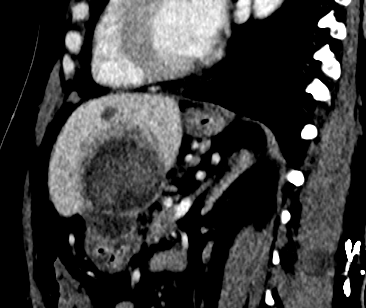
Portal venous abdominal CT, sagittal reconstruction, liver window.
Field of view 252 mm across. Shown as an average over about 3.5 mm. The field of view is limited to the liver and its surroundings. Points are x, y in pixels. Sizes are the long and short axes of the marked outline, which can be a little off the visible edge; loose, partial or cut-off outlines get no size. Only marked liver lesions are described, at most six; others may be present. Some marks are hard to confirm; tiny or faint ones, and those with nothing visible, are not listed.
- Findings: One marked liver lesion appears as two separate parts on this plane. (1a) Poorly enhancing, hypoattenuating part, 63 by 61 mm, in the left liver lobe, at (116, 174). (1b) Hypoattenuating part, in the left lobe, at (108, 114).
- Appearance: Part 1a is hypoattenuating to the liver parenchyma by about 55 HU (50 versus 105 HU).